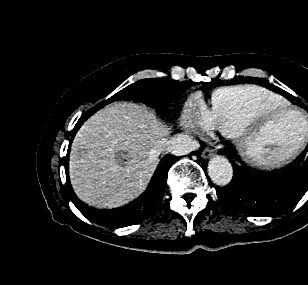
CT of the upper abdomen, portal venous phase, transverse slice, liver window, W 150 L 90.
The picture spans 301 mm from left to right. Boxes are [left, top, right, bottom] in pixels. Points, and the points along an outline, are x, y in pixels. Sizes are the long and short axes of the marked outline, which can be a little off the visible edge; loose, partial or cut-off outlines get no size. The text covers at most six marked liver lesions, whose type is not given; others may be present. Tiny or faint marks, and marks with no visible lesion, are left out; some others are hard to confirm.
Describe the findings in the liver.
Two marked liver lesions are seen on this slice. (1) Hypoattenuating lesion, 18 x 16 mm, in the right liver lobe, outline 121,149 126,150 129,153 130,156 130,159 125,166 119,165 115,159 115,152 117,150. (2) Faintly hypoattenuating lesion, in the right hepatic lobe, at (81, 152).
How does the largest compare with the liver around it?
Lesion 1 measures about 80 HU against about 110 HU in the liver around it.